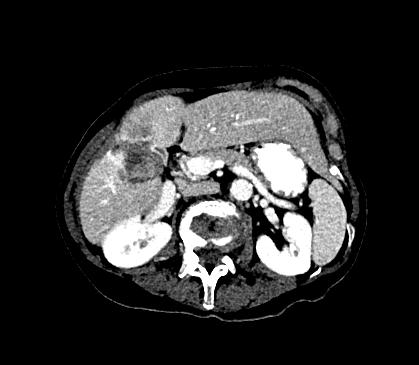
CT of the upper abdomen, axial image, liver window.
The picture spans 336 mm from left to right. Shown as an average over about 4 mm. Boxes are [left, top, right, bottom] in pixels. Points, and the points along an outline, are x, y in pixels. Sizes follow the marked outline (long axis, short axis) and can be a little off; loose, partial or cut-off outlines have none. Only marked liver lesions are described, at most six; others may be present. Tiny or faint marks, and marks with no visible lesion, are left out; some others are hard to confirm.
Description: Lobulated hypoattenuating mass lesion mainly in the right lobe, about 54 x 31 mm overall. Its attenuation is about 100 HU; the adjacent liver is about 140 HU. Its attenuation is heterogeneous, from about 60 to 130 HU. It may consist of adjoining lesions. Location on the image: [120, 118, 161, 183].
Impression: Lobulated hypoattenuating mass lesion, 5.4 cm, mainly in the right lobe.